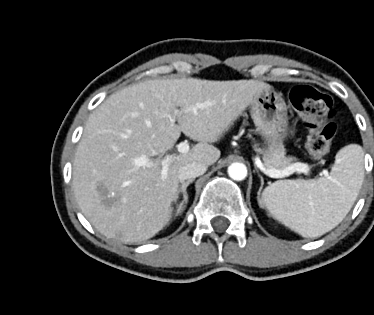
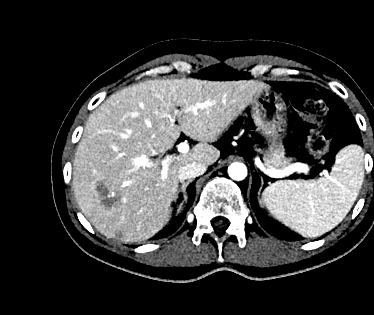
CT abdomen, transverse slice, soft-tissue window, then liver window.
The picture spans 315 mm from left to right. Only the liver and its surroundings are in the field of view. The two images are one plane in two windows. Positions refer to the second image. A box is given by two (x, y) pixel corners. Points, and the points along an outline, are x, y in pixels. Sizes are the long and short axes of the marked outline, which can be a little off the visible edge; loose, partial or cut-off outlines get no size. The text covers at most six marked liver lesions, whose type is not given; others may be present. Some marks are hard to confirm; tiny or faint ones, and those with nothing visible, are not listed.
This slice shows an oval hypoattenuating lesion in the right hepatic lobe, toward the back, about 24 x 16 mm. Its attenuation is about 85 HU; the adjacent liver is about 120 HU. Location on the image: (96, 182)-(120, 207).